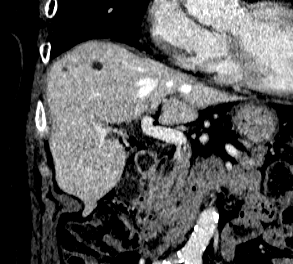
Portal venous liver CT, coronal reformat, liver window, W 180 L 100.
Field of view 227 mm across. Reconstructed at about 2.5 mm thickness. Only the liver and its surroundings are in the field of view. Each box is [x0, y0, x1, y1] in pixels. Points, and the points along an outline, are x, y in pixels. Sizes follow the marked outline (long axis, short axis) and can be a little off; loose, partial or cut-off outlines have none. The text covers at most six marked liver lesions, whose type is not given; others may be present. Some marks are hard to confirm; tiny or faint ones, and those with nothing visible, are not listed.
FINDINGS: Two marked liver lesions are seen on this plane. (1) Hypoattenuating focal lesion, 0.9 x 0.7 cm, in the right lobe, outline 94,61 98,61 102,64 101,69 98,70 92,67 92,63. (2) Hypoattenuating lesion, 0.5 cm, in the right lobe, within [62, 67, 67, 71]. At this size, both are too small to characterize.
Conclusion: Two liver lesions in the right lobe, the largest 9 mm on this plane.